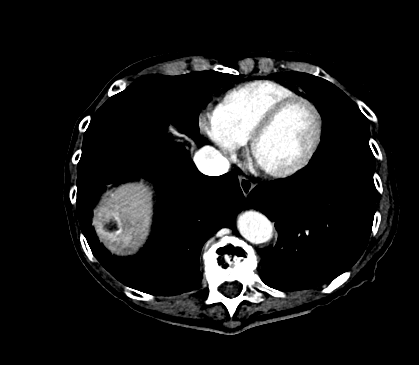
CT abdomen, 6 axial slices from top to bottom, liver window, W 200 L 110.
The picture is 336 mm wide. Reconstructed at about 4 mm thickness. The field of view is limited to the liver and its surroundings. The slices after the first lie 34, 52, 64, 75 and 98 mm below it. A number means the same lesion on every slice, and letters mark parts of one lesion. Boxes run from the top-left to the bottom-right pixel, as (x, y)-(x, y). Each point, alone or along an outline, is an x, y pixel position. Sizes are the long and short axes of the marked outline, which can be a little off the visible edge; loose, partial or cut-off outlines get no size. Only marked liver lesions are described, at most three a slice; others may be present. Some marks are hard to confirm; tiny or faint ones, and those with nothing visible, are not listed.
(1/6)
(1) This slice shows a hypoattenuating focal lesion in the right hepatic lobe. This slice passes near its upper end. It measures about 45 HU against about 125 HU in the liver around it. It is well circumscribed. Location on the image: (109, 225).
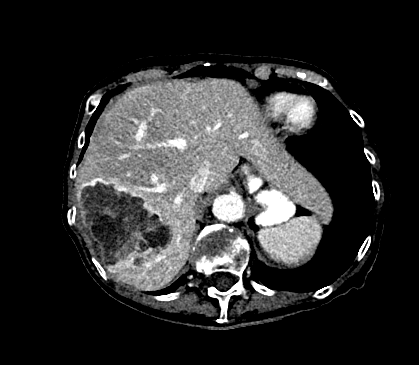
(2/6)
(1) This slice shows a hypoattenuating mass lesion in the right liver lobe, about 81 x 59 mm. Its attenuation is about 55 HU; the adjacent liver is about 135 HU. Its attenuation is heterogeneous, from about 25 to 105 HU. Location on the image: (81, 183)-(170, 265).
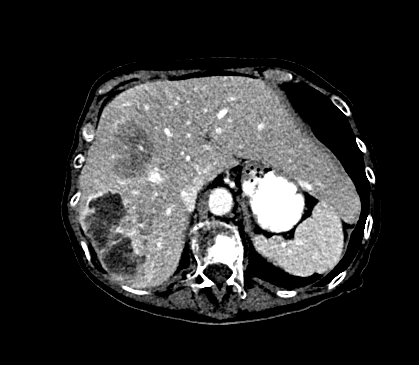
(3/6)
There are three marked areas on this slice; they are parts of two liver lesions. (1a) 70 x 38 mm hypoattenuating part in the right hepatic lobe, within (84, 193)-(145, 277). (2) Hypoattenuating lesion mainly in the right lobe, at (134, 161). This slice passes near its upper end. (1b) Hypoattenuating part, in the right lobe, at (140, 219). Part 1a's attenuation is about 60 HU; the adjacent liver is about 135 HU. It is heterogeneous, ranging from about 35 to 145 HU.
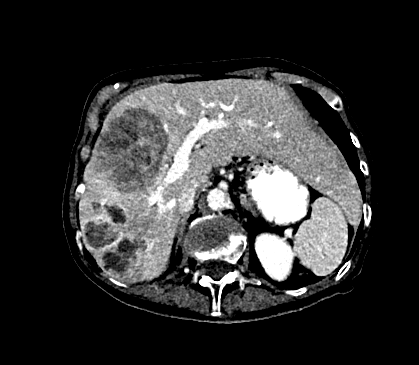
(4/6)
This slice shows two marked liver lesions. (2) Oval hypoattenuating mass, 69 x 52 mm, mostly in the right hepatic lobe, within (97, 108)-(166, 191). (1) Large hypoattenuating mass, in the right lobe, at (120, 257). Lesion 2 measures about 85 HU against about 140 HU in the liver around it. It is well circumscribed.
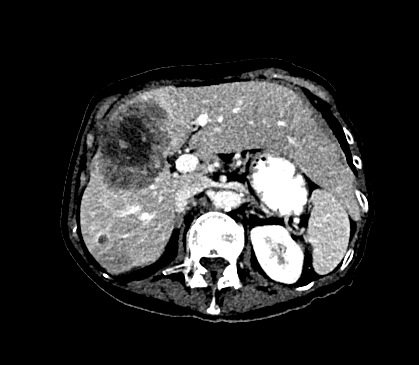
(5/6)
There are three marked areas on this slice; they are parts of two liver lesions. (2) 79 x 56 mm hypoattenuating lesion mainly in the right lobe, within (98, 100)-(170, 189). (1a) Hypoattenuating part, in the right hepatic lobe, toward the back, at (122, 259). This slice passes near its lower end. (1b) Hypoattenuating part in the right lobe, toward the back, at (102, 239). It is larger on the slices above. Lesion 2 measures about 70 HU against about 140 HU in the liver around it. It is heterogeneous, ranging from about 30 to 105 HU.
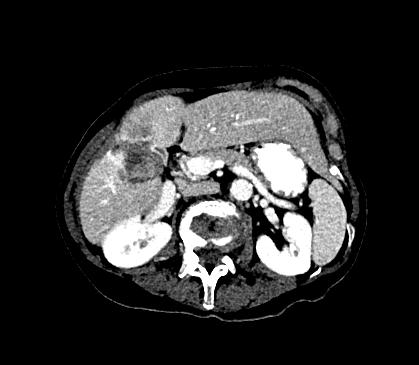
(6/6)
(2) A hypoattenuating lesion is seen mainly in the right lobe; it measures about 54 x 31 mm overall on this slice. Its attenuation is about 100 HU; the adjacent liver is about 140 HU. It is heterogeneous, ranging from about 60 to 130 HU. It lies within (120, 118)-(161, 183).
Summary: Marked liver lesions in the right lobe; areas that are separate on one slice join above or below it.